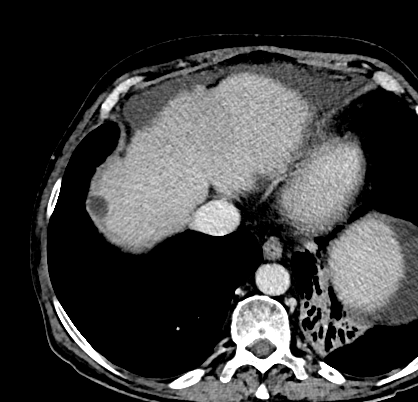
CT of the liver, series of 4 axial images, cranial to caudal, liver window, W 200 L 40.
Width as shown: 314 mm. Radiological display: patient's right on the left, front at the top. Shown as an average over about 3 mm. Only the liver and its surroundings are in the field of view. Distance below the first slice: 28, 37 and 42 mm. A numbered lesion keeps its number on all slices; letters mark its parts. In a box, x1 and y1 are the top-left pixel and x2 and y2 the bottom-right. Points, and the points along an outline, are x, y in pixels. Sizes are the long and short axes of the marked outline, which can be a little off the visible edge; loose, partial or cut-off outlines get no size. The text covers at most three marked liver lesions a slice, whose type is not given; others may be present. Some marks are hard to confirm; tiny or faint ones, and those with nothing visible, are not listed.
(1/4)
(1) This slice shows a hypoattenuating focal lesion in the right lobe. This slice passes near its upper end. It measures about 0 HU against about 65 HU in the liver around it. Position: (98, 205).
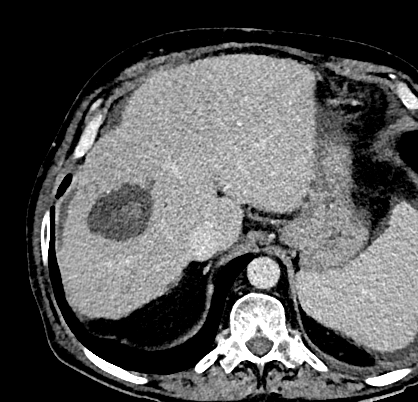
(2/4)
(1) There is an ovoid hypoattenuating focal lesion in the right hepatic lobe, measuring about 53 by 40 mm. It measures about 10 HU against about 65 HU in the liver around it. It is well defined. Its bounding box is x1=88 y1=183 x2=152 y2=240.
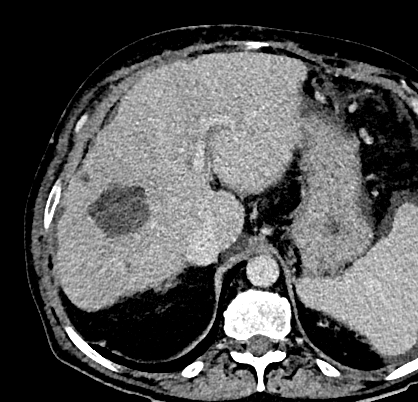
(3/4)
Two marked liver lesions are seen on this slice. (1) 46 by 39 mm round hypoattenuating focal lesion in the right lobe, within x1=89 y1=185 x2=149 y2=236. (2) Hypoattenuating lesion, 8 by 6 mm, in the right hepatic lobe, within x1=80 y1=174 x2=89 y2=182. Lesion 2 is too small to characterize. Lesion 1 is hypoattenuating to the liver parenchyma by about 50 HU (10 versus 60 HU).
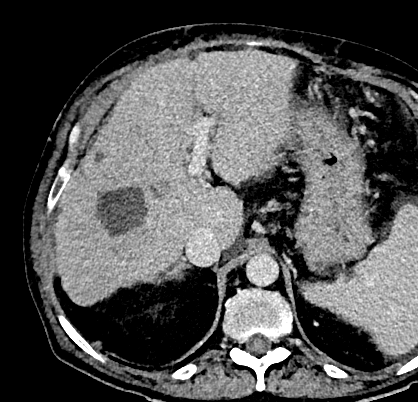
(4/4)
This slice shows two marked liver lesions. (1) Hypoattenuating focal lesion, 42 by 39 mm, in the right liver lobe, within x1=96 y1=187 x2=146 y2=235. (3) Hypoattenuating focal lesion, 8 mm, in the right lobe, within x1=95 y1=152 x2=103 y2=161. At this size, lesion 3 is too small to characterize. Lesion 1's attenuation is about 10 HU; the adjacent liver is about 60 HU.
Impression: Three marked liver lesions are seen on these slices in the right lobe. The largest is 5.0 x 4.3 x 6.2 cm in extent (transverse x anteroposterior x craniocaudal), about 53 mL.